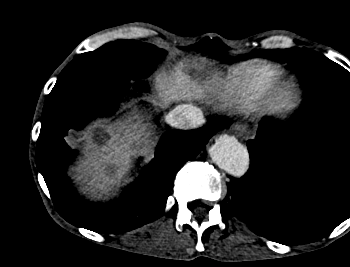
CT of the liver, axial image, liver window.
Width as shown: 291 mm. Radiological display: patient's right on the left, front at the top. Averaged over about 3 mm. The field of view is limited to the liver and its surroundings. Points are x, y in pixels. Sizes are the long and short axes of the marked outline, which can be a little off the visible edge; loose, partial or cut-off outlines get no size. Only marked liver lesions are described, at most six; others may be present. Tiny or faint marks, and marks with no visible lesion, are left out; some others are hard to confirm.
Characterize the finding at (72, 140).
Hypoattenuating focal lesion in the right hepatic lobe. Its attenuation is about 60 HU; the adjacent liver is about 95 HU.
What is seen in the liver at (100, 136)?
Round hypoattenuating lesion in the right liver lobe, about 17 by 15 mm. It measures about 45 HU against about 75 HU in the liver around it.
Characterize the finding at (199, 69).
Hypoattenuating focal lesion in the left liver lobe, about 29 by 24 mm. It measures about 65 HU against about 85 HU in the liver around it.